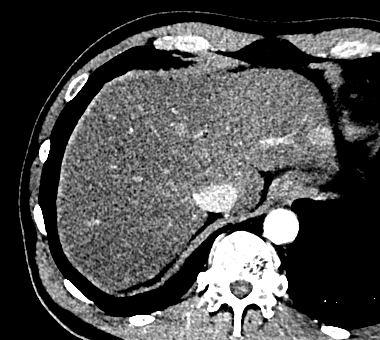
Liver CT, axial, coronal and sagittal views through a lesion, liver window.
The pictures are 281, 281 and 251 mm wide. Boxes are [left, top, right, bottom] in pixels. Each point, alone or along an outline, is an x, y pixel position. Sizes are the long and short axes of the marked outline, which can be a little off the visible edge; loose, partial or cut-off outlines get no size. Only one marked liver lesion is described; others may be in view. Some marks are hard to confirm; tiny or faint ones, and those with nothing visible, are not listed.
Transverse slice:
There is a focal lesion in the left hepatic lobe, subcapsular, measuring about 18 by 14 mm. It lies within [309, 129, 331, 147].
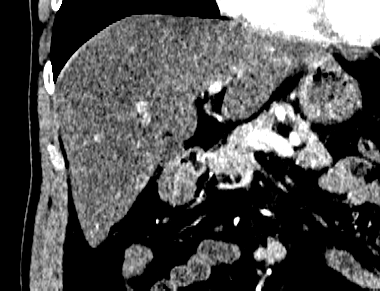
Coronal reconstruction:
Position: (319, 57).
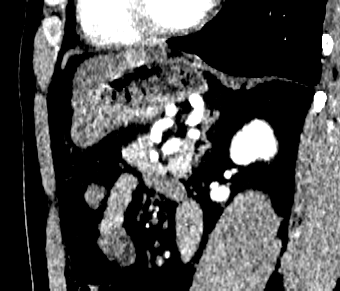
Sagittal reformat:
It lies at (138, 57).
IMPRESSION: Focal lesion in the left hepatic lobe.